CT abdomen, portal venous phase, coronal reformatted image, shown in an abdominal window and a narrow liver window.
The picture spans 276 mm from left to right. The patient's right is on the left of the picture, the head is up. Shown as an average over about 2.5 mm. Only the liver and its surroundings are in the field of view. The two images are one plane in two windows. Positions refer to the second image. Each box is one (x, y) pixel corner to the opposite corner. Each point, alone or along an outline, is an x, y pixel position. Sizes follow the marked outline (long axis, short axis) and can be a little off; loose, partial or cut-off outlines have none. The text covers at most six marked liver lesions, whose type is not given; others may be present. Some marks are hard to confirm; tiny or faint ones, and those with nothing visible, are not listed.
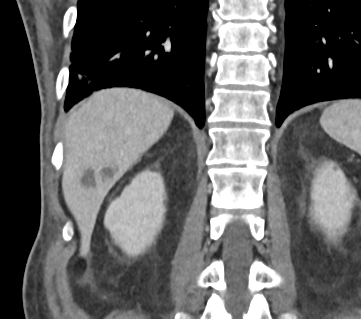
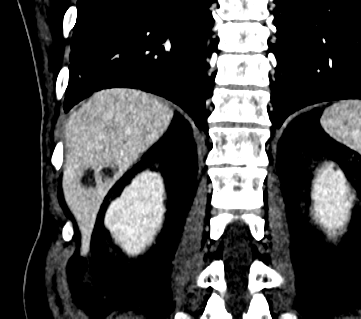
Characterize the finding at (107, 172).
Hypoattenuating lesion in the right hepatic lobe, about 14 by 11 mm. It measures about 35 HU against about 105 HU in the liver around it.
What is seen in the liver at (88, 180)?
Hypoattenuating lesion in the right lobe, about 16 by 12 mm. Its attenuation is about 25 HU; the adjacent liver is about 105 HU. It is well defined.